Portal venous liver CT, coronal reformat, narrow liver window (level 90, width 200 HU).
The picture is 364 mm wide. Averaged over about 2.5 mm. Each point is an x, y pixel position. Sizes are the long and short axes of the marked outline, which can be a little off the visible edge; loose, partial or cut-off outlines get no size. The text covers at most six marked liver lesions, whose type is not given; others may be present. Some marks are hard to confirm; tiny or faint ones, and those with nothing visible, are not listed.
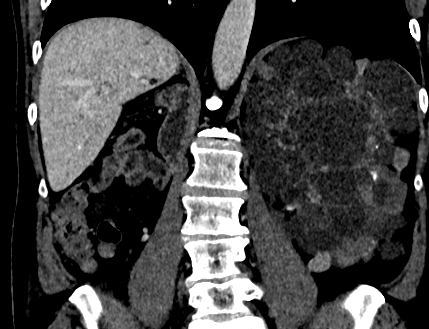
This plane shows two marked liver lesions. (1) Hypoattenuating lesion, 0.8 x 0.6 cm, in the right hepatic lobe, at (153, 81). (2) Hypoattenuating lesion, 0.4 cm, in the right liver lobe, at (146, 42). Both are too small to characterize.